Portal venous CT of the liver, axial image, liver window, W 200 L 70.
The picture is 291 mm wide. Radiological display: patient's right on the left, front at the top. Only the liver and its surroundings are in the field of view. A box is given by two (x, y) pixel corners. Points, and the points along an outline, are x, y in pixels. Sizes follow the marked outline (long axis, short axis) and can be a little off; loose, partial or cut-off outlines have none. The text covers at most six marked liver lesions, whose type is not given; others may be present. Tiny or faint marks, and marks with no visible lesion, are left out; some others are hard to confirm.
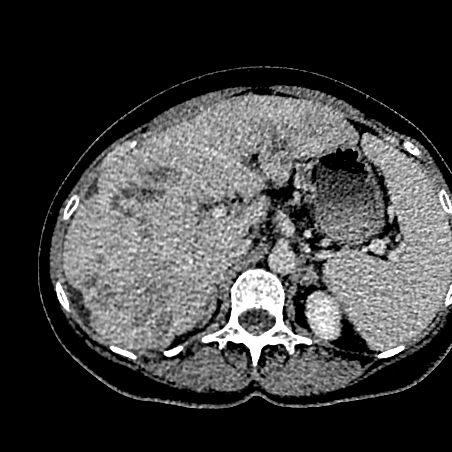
Description: This slice shows at least five marked areas, which belong to at least three liver lesions. (1) Hypoattenuating mass, mostly in the right hepatic lobe, at (127, 202). (2a) Faintly hypoattenuating part, in the right lobe, at (149, 305). (3) Hypoattenuating mass lesion in the left liver lobe, at (276, 141). (2b) Faintly hypoattenuating part in the right hepatic lobe, at (104, 291). (2c) 0.7 x 0.5 cm hypoattenuating part in the right hepatic lobe, within (87, 279)-(96, 287). Lesion 1 is hypoattenuating to the liver parenchyma by about 35 HU (60 versus 95 HU). It is partially enhancing, ranging from about 30 to 100 HU. It could be a cluster of lesions or two adjacent lesions that have merged.
Conclusion: Multiple liver lesions in both lobes. All are hypoattenuating to the liver.